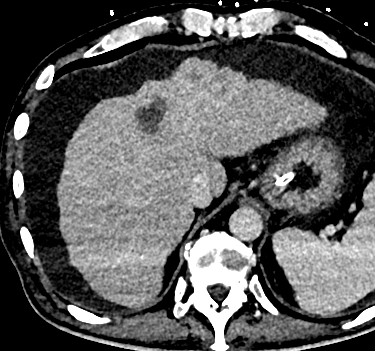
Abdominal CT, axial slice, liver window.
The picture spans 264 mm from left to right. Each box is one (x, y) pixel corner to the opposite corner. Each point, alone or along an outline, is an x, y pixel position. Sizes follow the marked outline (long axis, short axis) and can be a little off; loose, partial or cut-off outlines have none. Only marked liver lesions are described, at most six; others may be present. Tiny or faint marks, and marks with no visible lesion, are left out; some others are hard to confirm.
There is an oval hypoattenuating lesion in the liver, measuring about 27 x 20 mm. It is hypoattenuating to the liver parenchyma by about 45 HU (50 versus 95 HU). Location on the image: (135, 97) to (167, 133).